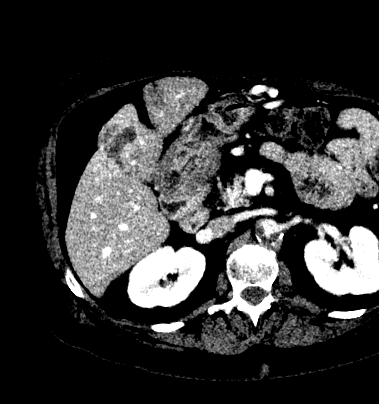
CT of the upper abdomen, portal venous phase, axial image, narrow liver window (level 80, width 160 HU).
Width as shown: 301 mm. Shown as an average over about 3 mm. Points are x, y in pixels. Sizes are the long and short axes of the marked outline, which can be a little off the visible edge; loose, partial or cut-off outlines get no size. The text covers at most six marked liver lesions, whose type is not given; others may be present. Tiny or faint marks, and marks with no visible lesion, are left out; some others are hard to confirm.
{"findings": "There is an oval hypoattenuating mass in the right lobe, anteriorly, measuring about 30 by 23 mm.", "appearance": "It measures about 60 HU against about 110 HU in the liver around it. It enhances only in part, measuring from about 30 to 95 HU.", "impression": "Oval hypoattenuating mass, 3.0 cm, in the right lobe."}